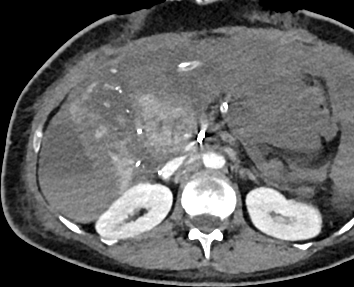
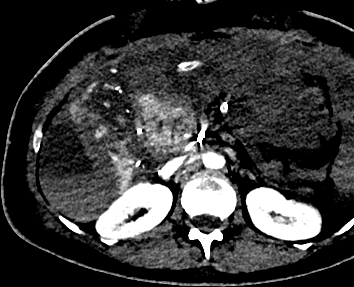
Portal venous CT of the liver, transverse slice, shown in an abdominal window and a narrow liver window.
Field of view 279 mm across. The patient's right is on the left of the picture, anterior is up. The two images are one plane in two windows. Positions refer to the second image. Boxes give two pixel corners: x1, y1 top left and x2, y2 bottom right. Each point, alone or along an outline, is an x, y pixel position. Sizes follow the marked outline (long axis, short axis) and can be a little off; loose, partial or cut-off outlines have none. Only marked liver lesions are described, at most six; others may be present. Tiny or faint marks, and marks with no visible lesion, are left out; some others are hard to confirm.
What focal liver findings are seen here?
A large lesion is seen in the right liver lobe.
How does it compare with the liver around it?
It is partially enhancing, ranging from about 20 to 85 HU.
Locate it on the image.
It lies at (83, 177).